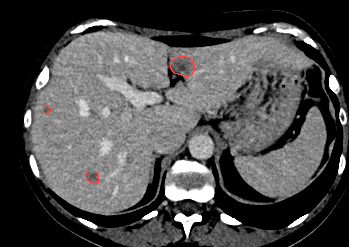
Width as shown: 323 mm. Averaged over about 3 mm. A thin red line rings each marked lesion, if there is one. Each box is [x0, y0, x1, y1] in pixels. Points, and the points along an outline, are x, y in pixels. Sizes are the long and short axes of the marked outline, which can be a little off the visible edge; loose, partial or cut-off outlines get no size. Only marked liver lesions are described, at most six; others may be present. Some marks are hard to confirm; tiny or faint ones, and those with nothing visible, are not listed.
CT of the liver, portal venous phase, transverse slice, narrow liver window (level 100, width 200 HU).
- Findings: Three focal liver lesions are marked on this slice. (1) 2.2 x 1.6 cm ovoid hypoattenuating lesion in the left lobe, at (182, 65). (2) Hypoattenuating lesion, 1.2 x 1.0 cm, in the right hepatic lobe, toward the back, at (91, 176). (3) 0.6 cm hypoattenuating lesion in the right hepatic lobe, at (46, 109). Lesion 3 is too small to characterize.
- Appearance: Lesion 1 measures about 75 HU against about 105 HU in the liver around it.
- Impression: Three liver lesions in both lobes, the largest 2.2 cm on this slice. All are hypoattenuating to the liver.